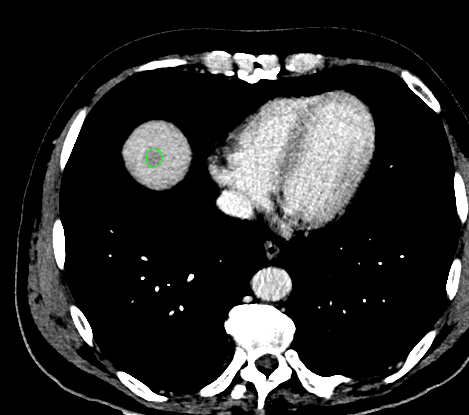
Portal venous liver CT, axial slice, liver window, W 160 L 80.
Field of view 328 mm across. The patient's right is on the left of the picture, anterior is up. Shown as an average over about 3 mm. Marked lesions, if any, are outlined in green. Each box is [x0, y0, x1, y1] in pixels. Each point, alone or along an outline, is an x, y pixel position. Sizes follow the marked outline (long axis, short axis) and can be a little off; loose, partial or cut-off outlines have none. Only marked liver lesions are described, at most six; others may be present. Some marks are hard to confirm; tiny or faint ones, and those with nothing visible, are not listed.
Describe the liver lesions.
This slice shows a rounded hypoattenuating lesion in the liver, about 12 by 11 mm.
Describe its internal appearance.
It measures about 90 HU against about 115 HU in the liver around it.